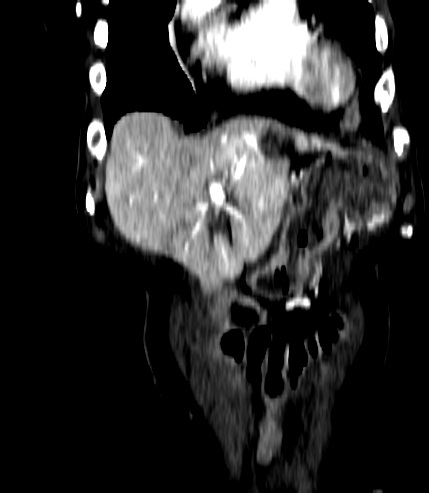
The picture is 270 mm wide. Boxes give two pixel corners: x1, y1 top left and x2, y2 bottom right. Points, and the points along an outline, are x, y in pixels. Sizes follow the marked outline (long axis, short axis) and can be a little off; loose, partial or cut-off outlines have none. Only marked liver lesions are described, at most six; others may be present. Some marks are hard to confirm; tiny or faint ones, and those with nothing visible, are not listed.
Abdominal CT, coronal reformat, liver window, W 150 L 120.
There is an ovoid hypoattenuating lesion in the left liver lobe, measuring about 2.4 x 1.7 cm. It is hypoattenuating to the liver parenchyma by about 70 HU (65 versus 135 HU). Its bounding box is x1=259 y1=131 x2=295 y2=158.